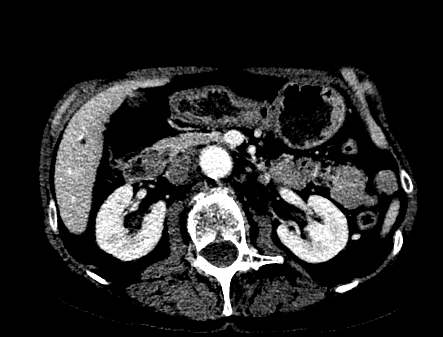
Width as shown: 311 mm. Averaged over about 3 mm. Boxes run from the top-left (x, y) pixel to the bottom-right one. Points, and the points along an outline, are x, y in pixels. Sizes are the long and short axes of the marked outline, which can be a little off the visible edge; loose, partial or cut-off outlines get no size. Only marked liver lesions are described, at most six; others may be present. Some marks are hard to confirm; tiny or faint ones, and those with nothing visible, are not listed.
Portal venous CT of the liver, axial slice, narrow liver window (level 90, width 160 HU).
{"findings": "A hypoattenuating lesion is seen in the right hepatic lobe; it measures about 5 mm on this slice. At this size it is too small to characterize.", "position": "(80, 138) to (86, 144).", "impression": "Hypoattenuating lesion in the right hepatic lobe, up to 5 mm here."}